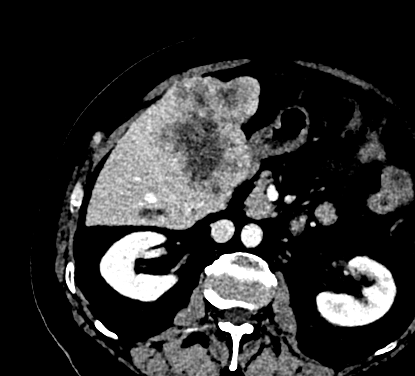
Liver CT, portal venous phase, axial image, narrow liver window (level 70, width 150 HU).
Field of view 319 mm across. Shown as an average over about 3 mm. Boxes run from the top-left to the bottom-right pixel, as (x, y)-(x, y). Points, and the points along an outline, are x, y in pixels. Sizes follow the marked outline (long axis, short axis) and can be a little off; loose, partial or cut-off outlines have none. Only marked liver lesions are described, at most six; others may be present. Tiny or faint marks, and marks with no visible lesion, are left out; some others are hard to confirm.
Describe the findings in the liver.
This slice shows a large lobulated hypoattenuating lesion mainly in the left lobe.
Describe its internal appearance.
It is hypoattenuating to the liver parenchyma by about 35 HU (60 versus 95 HU). It is partially enhancing, ranging from about 25 to 90 HU. It may consist of adjoining lesions.
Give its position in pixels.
Location on the image: (199, 140).